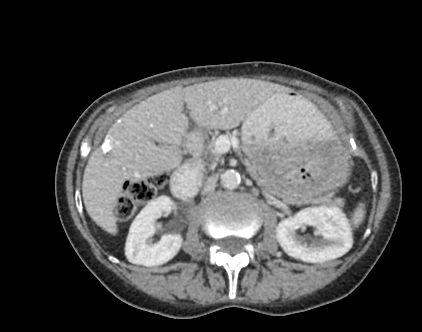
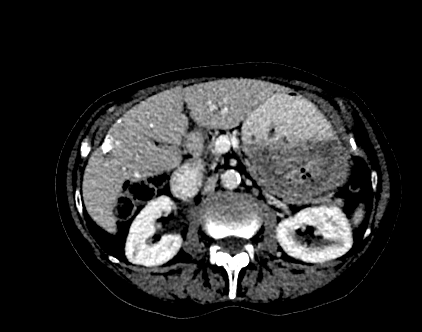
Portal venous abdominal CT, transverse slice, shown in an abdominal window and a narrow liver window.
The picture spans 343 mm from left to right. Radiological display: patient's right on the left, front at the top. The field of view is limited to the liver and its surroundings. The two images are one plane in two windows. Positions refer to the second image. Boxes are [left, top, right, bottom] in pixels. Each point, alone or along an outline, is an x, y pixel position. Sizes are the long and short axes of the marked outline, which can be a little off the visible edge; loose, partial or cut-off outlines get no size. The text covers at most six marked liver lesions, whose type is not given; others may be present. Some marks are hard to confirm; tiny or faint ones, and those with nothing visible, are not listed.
- Findings: A markedly hyperattenuating focal lesion is seen in the right liver lobe.
- Appearance: A markedly hyperattenuating focus of over 300 HU lies within it at (105, 147).
- Position: It lies at (105, 149).
- Impression: Markedly hyperattenuating focal lesion in the right liver lobe on this slice.